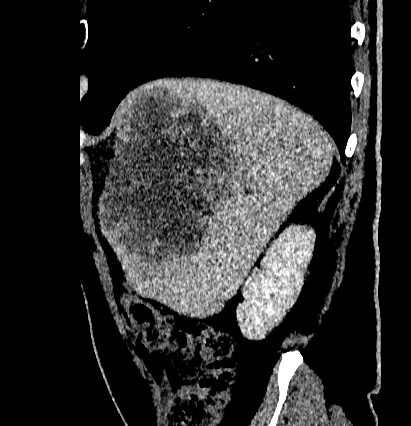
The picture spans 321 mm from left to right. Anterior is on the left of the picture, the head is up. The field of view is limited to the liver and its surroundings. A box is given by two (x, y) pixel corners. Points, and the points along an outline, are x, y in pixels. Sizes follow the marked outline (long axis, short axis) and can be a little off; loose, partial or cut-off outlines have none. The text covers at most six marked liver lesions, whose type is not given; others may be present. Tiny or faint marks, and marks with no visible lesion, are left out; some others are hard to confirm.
Abdominal CT, sagittal reconstruction, liver window.
Description: There is a large hypoattenuating mass lesion in the right liver lobe. It is hypoattenuating to the liver parenchyma by about 40 HU (40 versus 80 HU). Location on the image: (160, 210).
Conclusion: Large hypoattenuating mass lesion in the right liver lobe on this plane.